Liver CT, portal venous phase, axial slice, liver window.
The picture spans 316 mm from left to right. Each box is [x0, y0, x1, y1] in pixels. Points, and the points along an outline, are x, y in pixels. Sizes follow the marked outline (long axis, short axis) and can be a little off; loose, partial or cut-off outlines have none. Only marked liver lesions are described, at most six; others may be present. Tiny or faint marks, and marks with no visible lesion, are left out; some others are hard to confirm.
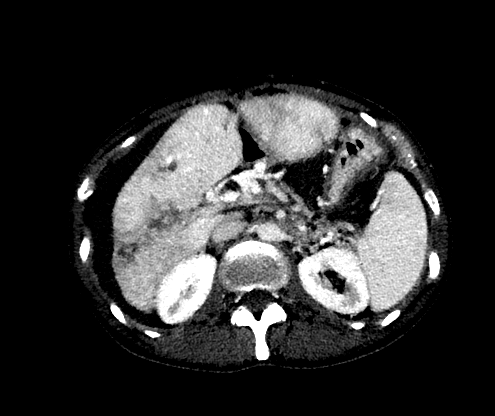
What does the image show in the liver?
Three marked liver lesions are seen on this slice. (1) Hypoattenuating lesion in the right hepatic lobe, at (167, 215). (2) Hypoattenuating lesion in the right hepatic lobe, at (126, 252). This slice passes near its lower end. (3) Hypoattenuating lesion, in the liver, at (172, 167).
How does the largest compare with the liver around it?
Lesion 1 measures about 115 HU against about 160 HU in the liver around it.